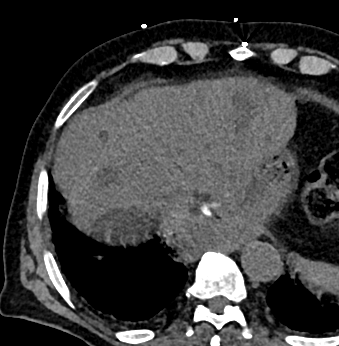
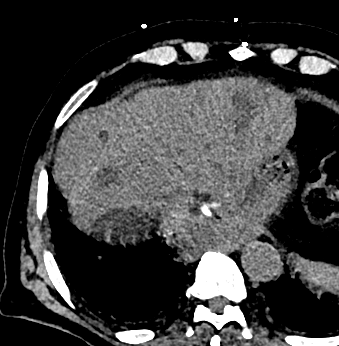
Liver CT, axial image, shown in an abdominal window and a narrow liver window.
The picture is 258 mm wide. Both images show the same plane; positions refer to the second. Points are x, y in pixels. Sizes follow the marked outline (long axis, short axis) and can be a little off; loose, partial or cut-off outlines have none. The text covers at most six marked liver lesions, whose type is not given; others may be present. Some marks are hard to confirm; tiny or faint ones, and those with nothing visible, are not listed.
On this image: This slice shows four marked liver lesions. (1) Lesion, in the right lobe, at (117, 224). It is larger on the slices below. (2) Ovoid lesion, in the left liver lobe, at (245, 106). It is larger on the slices below. (3) Rounded focal lesion, 1.9 x 1.6 cm, in the right hepatic lobe, at (107, 176). (4) 1.0 x 0.8 cm rounded lesion in the right hepatic lobe, at (103, 135).
IMPRESSION: Multiple liver lesions in both lobes.